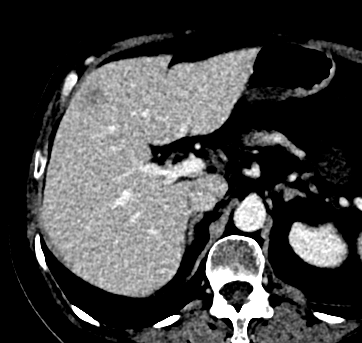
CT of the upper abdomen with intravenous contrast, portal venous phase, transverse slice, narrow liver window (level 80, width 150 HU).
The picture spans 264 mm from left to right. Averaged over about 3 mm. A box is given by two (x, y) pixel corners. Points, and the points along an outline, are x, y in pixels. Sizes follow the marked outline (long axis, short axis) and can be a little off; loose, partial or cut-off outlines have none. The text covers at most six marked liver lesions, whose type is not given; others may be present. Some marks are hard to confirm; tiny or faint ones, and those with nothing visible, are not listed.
- Findings: This slice shows a round hypoattenuating lesion in the right liver lobe, toward the front, about 16 by 14 mm.
- Appearance: It is hypoattenuating to the liver parenchyma by about 20 HU (80 versus 100 HU).
- Position: Its edge follows (89, 87) (100, 88) (103, 92) (103, 99) (96, 104) (86, 103) (83, 100) (83, 94).
- Impression: Round hypoattenuating lesion in the right liver lobe, up to 1.6 cm here.